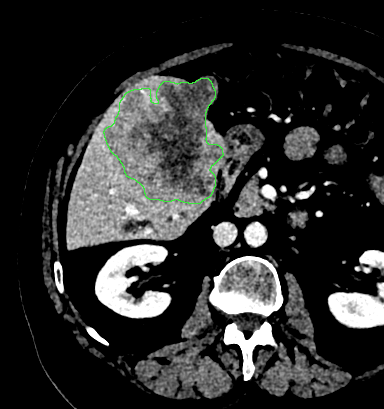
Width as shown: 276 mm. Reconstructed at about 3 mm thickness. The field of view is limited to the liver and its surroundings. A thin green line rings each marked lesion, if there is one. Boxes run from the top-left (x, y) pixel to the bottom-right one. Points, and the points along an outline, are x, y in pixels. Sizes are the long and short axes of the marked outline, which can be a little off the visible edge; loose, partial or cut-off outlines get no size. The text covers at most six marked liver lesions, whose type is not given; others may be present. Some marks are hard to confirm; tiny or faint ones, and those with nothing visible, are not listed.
Liver CT with intravenous contrast, portal venous phase, axial slice, narrow liver window (level 80, width 150 HU).
Hypoattenuating lesion in the liver, about 95 by 88 mm overall. It is hypoattenuating to the liver parenchyma by about 35 HU (65 versus 100 HU). It is partially enhancing, ranging from about 30 to 100 HU. Its outline is notched, as when neighboring lesions touch.